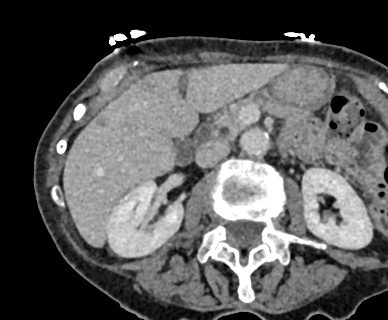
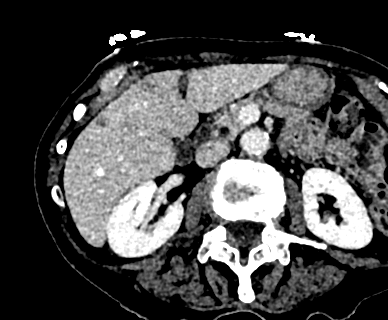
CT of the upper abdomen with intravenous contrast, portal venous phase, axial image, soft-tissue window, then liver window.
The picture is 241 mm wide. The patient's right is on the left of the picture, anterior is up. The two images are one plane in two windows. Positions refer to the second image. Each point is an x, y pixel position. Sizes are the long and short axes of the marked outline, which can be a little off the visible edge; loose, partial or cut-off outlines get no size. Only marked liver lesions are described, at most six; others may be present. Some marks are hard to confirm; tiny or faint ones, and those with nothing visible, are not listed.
A hypoattenuating focal lesion is seen in the right liver lobe; it measures about 6 mm on this slice. At this size it is too small to characterize. Location on the image: (102, 122).